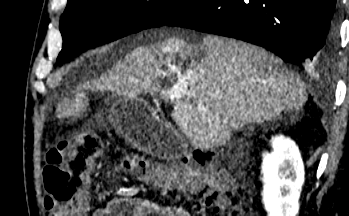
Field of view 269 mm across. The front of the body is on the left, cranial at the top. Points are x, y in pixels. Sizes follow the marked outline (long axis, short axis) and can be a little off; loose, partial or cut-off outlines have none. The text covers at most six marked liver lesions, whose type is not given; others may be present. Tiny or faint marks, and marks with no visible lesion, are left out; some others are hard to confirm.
CT of the liver, sagittal reconstruction, liver window, W 200 L 50.
FINDINGS: Heterogeneous lesion in the right lobe. It is heterogeneous, ranging from about 5 to 120 HU. Location on the image: (179, 71).
Conclusion: Heterogeneous lesion in the right lobe.